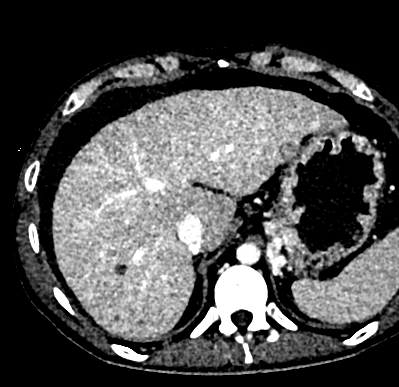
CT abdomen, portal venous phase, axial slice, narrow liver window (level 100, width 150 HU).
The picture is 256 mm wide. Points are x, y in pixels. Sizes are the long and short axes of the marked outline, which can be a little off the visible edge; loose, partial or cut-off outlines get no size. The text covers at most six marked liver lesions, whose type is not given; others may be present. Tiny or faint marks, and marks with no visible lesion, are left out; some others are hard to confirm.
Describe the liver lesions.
At least two marked liver lesions are seen on this slice. (1) 1.2 x 1.2 cm rounded slightly hypoattenuating focal lesion in the left lobe, at (288, 151). (2) Hypoattenuating lesion, 0.8 cm, in the right lobe, posteriorly, at (121, 269). At this size, lesion 2 is too small to characterize.
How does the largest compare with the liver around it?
Lesion 1's attenuation is about 110 HU; the adjacent liver is about 125 HU.